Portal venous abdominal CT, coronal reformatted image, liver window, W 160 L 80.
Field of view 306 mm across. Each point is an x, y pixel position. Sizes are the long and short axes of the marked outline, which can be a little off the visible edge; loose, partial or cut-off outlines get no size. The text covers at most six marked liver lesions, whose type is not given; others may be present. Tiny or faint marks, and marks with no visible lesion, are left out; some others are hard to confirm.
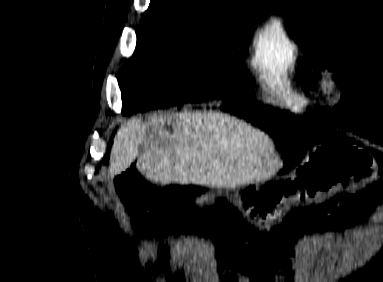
Findings: There is a mildly hypoattenuating lesion in the liver. Its attenuation is about 75 HU; the adjacent liver is about 85 HU. It lies at (156, 134).
Summary: Mildly hypoattenuating lesion in the liver on this plane.